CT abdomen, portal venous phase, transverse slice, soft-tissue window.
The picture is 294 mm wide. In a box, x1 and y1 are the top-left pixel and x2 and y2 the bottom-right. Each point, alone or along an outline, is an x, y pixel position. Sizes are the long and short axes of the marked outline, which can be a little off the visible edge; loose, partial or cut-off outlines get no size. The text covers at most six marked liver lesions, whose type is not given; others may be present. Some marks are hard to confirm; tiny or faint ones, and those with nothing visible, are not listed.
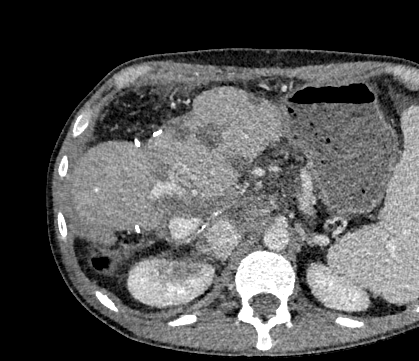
Findings: This slice shows four marked liver lesions. (1) Poorly enhancing, hypoattenuating focal lesion, 20 x 18 mm, in the liver, outline 208,123 216,124 221,128 222,139 220,144 215,148 206,147 196,137 196,131. (2) 15 x 12 mm poorly enhancing, hypoattenuating focal lesion in the liver, outline 174,122 181,122 188,128 189,133 184,139 176,139 173,136 170,129 170,124. (3) Hypoattenuating lesion in the liver, at (238, 162). (4) Hypoattenuating lesion in the left liver lobe, subcapsular, at (255, 100). Lesion 1 is hypoattenuating to the liver parenchyma by about 55 HU (40 versus 95 HU).
Impression: Multiple liver lesions. All are hypoattenuating to the liver.